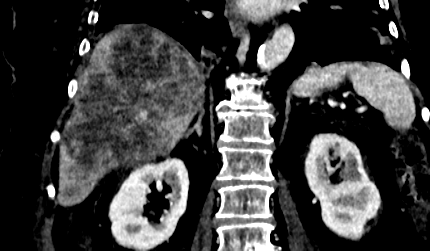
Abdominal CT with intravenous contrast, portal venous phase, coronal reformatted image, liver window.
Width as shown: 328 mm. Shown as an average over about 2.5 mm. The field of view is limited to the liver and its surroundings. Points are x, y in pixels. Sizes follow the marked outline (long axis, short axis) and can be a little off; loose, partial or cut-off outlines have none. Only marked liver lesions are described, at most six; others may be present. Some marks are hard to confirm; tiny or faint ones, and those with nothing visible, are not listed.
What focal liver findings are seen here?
This plane shows a lesion in the right liver lobe, subcapsular, about 128 x 78 mm.
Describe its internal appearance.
It enhances only in part, measuring from about 35 to 90 HU.